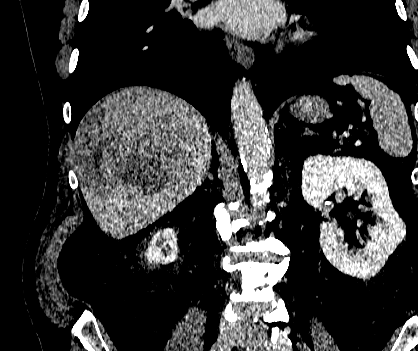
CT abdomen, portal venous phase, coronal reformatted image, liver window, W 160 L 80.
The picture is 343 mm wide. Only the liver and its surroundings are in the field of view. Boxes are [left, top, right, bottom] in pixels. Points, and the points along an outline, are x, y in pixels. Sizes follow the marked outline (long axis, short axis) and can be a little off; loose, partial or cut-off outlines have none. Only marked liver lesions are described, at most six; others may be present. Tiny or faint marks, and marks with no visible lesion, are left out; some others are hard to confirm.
On this image: This plane shows a large slightly hypoattenuating mass in the right liver lobe. It is hypoattenuating to the liver parenchyma by about 15 HU (70 versus 85 HU). It lies at (137, 147).
Summary: Large slightly hypoattenuating mass in the right liver lobe on this plane.